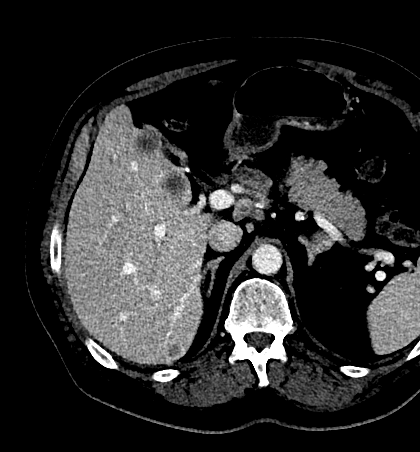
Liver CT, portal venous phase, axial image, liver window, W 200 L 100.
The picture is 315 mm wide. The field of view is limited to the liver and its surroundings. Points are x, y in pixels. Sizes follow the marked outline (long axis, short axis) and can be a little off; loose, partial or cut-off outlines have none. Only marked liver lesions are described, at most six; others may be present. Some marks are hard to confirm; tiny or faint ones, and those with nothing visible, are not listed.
{"findings": "There are three marked areas on this slice; they are parts of two liver lesions. (1a) Rounded hypoattenuating part, in the liver, at (176, 185). It is larger on the slices above. (1b) Round poorly enhancing, hypoattenuating part in the liver, at (147, 144). It is larger on the slices above. (2) Round hypoattenuating focal lesion, 10 x 9 mm, in the right liver lobe, toward the back, at (174, 351).", "appearance": "Part 1a measures about 60 HU against about 115 HU in the liver around it.", "impression": "Multiple liver lesions. All are hypoattenuating to the liver."}